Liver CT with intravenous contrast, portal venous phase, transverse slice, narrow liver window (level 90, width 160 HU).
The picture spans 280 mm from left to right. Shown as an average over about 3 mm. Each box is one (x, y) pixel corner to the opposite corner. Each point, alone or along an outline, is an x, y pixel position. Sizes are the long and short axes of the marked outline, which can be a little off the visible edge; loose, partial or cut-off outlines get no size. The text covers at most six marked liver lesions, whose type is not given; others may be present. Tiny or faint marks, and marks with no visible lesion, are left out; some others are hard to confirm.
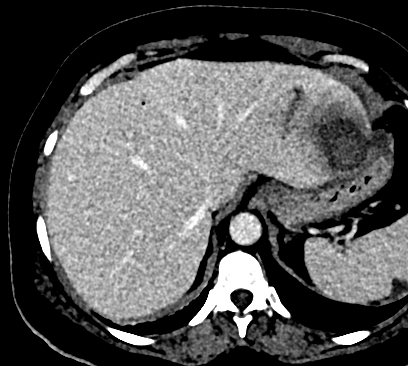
{"findings": "There is a hypoattenuating, poorly enhancing mass lesion in the left hepatic lobe, measuring about 46 by 36 mm.", "appearance": "Its attenuation is about 50 HU; the adjacent liver is about 95 HU.", "position": "333,104 354,112 363,123 369,135 368,152 364,159 353,167 338,168 328,163 323,158 314,139 314,126 316,121 326,111 326,109.", "impression": "Hypoattenuating, poorly enhancing mass lesion in the left hepatic lobe, 4.6 cm on this slice."}